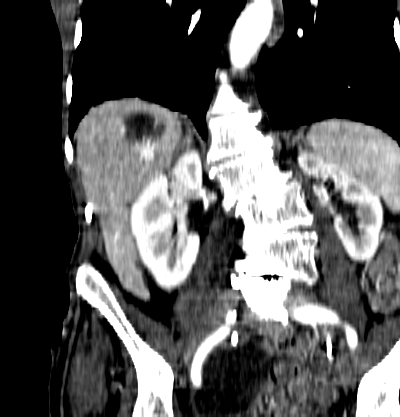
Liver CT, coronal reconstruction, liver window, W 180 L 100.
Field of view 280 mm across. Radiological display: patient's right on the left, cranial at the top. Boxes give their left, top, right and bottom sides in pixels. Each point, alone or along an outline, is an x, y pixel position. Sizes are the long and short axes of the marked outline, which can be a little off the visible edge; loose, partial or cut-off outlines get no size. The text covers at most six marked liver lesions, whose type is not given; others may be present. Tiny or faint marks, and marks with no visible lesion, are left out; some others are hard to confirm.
Findings: This plane shows a hypoattenuating lesion in the right lobe, about 2.9 x 2.4 cm. It is hypoattenuating to the liver parenchyma by about 80 HU (40 versus 120 HU). It is heterogeneous, ranging from about 15 to 75 HU. Outline: (137, 111) (144, 111) (145, 114) (152, 114) (152, 117) (155, 121) (157, 121) (157, 124) (163, 125) (163, 134) (160, 134) (159, 138) (148, 138) (147, 142) (129, 142) (129, 139) (126, 138) (125, 134) (126, 128) (124, 124) (124, 118) (126, 117) (126, 114) (136, 114).
Summary: Hypoattenuating lesion in the right lobe, 2.9 cm on this plane.